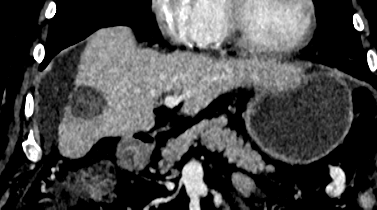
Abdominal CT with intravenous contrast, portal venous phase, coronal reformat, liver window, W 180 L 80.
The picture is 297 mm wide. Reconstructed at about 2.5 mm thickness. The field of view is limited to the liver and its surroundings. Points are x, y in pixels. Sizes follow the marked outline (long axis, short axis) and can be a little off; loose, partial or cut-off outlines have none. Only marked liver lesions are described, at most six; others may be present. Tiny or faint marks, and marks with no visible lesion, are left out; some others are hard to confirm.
{"findings": "This plane shows a poorly enhancing, hypoattenuating lesion in the right hepatic lobe, about 3.0 x 2.7 cm.", "appearance": "It is hypoattenuating to the liver parenchyma by about 55 HU (40 versus 95 HU).", "impression": "Poorly enhancing, hypoattenuating lesion in the right hepatic lobe, up to 3.0 cm here."}